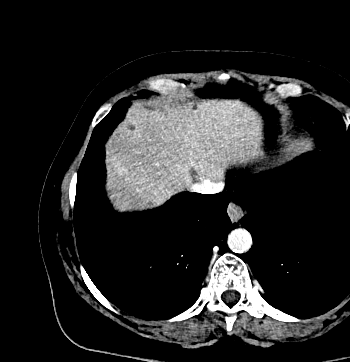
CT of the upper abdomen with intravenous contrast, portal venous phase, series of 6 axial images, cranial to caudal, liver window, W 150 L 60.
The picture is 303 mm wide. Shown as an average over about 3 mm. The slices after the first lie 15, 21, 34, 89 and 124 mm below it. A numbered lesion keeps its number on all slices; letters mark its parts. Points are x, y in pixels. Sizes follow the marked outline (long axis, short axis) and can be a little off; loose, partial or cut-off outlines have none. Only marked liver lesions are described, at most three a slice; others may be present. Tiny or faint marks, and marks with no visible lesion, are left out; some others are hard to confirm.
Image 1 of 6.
Three focal liver lesions are marked on this slice. (1) Poorly enhancing, hypoattenuating lesion, 15 x 6 mm, in the liver, at (193, 174). (2) 6 mm hypoattenuating lesion in the left lobe, at (195, 107). (3) 6 mm hypoattenuating lesion in the liver, at (130, 127). At this size, lesions 2 and 3 are too small to characterize. Lesion 1's attenuation is about 55 HU; the adjacent liver is about 90 HU.
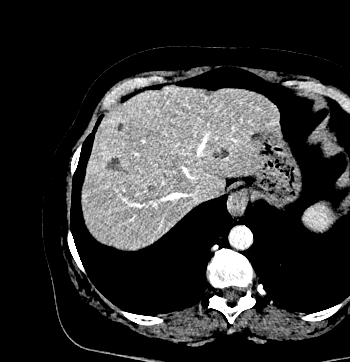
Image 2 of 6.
At least three marked liver lesions are seen on this slice. (4) 12 x 11 mm round hypoattenuating, poorly enhancing lesion in the right liver lobe, at (114, 164). (5) 14 x 8 mm hypoattenuating lesion in the left hepatic lobe, at (223, 153). (6) Hypoattenuating focal lesion, 5 mm, in the right hepatic lobe, anteriorly, at (120, 126). Lesion 6 is too small to characterize. Lesion 4 measures about 45 HU against about 90 HU in the liver around it.
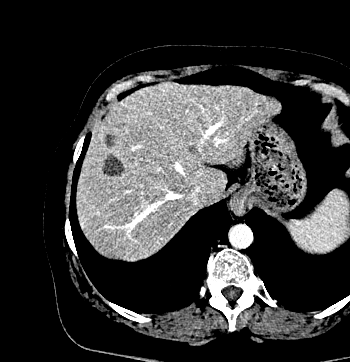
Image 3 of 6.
Two marked liver lesions are seen on this slice. (4) Round hypoattenuating lesion, 19 x 17 mm, in the right lobe, at (112, 166). (7) Hypoattenuating lesion, 11 x 9 mm, in the right hepatic lobe, at (109, 139). Lesion 4 is hypoattenuating to the liver parenchyma by about 55 HU (30 versus 85 HU). It is well circumscribed.
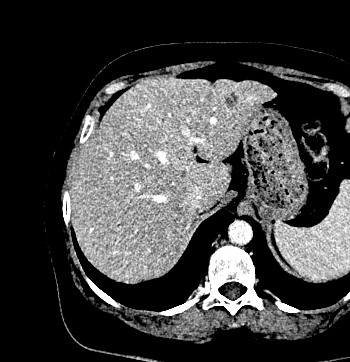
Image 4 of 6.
(8) A rounded hypoattenuating, poorly enhancing lesion is seen in the left liver lobe; it measures about 12 x 10 mm on this slice. Its attenuation is about 45 HU; the adjacent liver is about 85 HU. Position: (231, 100).
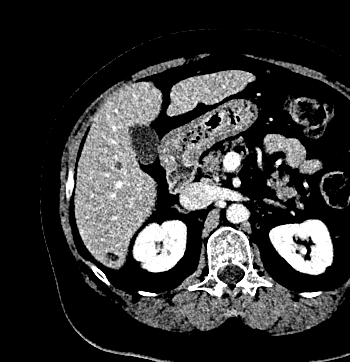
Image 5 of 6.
Two focal liver lesions are marked on this slice. (9) 11 x 9 mm hypoattenuating lesion in the right lobe, toward the back, at (110, 256). (10) Hypoattenuating lesion, 6 mm, in the right lobe, at (118, 165). Lesion 10 is too small to characterize. Lesion 9's attenuation is about 15 HU; the adjacent liver is about 80 HU. It is well defined.
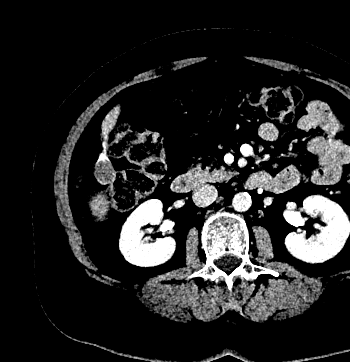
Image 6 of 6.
(11) Oval lesion in the right liver lobe, about 19 x 14 mm.
Summary: The scan holds more than 15 marked liver lesions in both lobes.